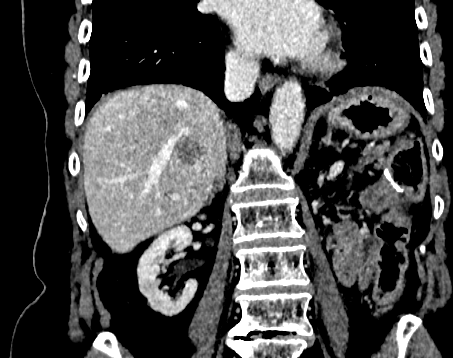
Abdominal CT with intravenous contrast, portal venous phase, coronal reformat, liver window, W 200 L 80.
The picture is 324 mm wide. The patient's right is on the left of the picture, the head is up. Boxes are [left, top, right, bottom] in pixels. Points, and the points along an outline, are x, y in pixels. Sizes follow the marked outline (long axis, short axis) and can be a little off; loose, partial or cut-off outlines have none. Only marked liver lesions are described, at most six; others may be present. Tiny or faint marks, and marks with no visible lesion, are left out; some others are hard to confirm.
There is a hypoattenuating focal lesion in the right liver lobe, measuring about 2.2 x 1.8 cm. Its attenuation is about 65 HU; the adjacent liver is about 110 HU. Outline: 184,138 188,138 189,140 199,144 205,151 202,156 190,164 183,163 176,150 176,144.